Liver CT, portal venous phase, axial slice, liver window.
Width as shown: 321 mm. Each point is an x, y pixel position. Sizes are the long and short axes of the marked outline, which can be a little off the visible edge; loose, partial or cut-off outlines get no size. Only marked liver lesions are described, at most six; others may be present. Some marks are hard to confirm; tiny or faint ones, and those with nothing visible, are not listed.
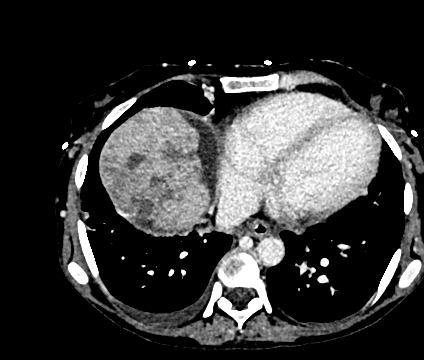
FINDINGS: A large hypoattenuating lesion is seen mostly in the right hepatic lobe. This slice passes near its upper end. Its attenuation is about 70 HU; the adjacent liver is about 95 HU. It enhances unevenly, from about 40 to 95 HU. It may consist of adjoining lesions. Position: (140, 195).
IMPRESSION: Large hypoattenuating lesion mostly in the right hepatic lobe.